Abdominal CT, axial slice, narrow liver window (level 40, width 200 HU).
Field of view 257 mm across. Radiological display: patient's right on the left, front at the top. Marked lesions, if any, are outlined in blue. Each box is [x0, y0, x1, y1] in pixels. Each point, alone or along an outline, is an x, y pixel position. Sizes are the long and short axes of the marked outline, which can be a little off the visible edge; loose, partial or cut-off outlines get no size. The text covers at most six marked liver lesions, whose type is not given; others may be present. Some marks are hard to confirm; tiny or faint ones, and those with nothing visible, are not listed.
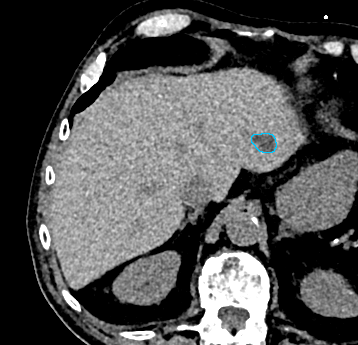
Oval hypoattenuating lesion in the left lobe, about 18 x 13 mm. Its attenuation is about 15 HU; the adjacent liver is about 60 HU.